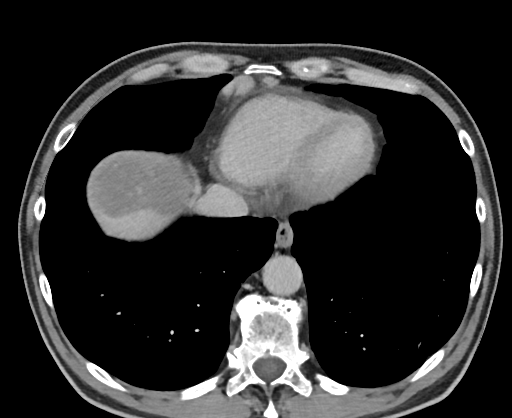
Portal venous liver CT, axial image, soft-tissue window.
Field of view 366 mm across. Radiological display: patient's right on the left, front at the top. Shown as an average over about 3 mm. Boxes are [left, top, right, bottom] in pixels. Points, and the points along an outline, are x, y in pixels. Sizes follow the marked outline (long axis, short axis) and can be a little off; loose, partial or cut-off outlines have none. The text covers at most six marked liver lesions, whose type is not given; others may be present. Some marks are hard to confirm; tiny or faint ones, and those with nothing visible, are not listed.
On this image: There is an ovoid hypoattenuating, poorly enhancing mass mainly in the right lobe, measuring about 72 x 46 mm. Its attenuation is about 60 HU; the adjacent liver is about 115 HU. Location on the image: [90, 151, 188, 219].
Impression: Ovoid hypoattenuating, poorly enhancing mass, 7.2 cm, mainly in the right lobe.